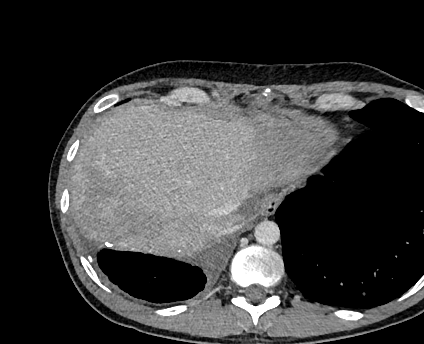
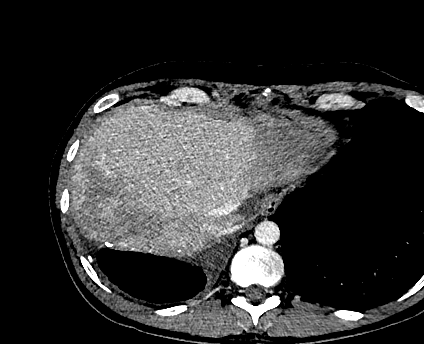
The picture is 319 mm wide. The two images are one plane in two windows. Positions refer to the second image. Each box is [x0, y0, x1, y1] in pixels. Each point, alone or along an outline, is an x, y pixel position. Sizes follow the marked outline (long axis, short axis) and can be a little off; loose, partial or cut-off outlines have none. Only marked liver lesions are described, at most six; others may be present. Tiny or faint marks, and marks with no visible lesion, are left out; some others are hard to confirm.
CT abdomen, portal venous phase, axial image, soft-tissue window, then liver window.
Findings: One marked liver lesion appears as two separate parts on this slice. (1a) Hypoattenuating part in the right liver lobe, posteriorly, at (136, 223). (1b) Faintly hypoattenuating part in the right liver lobe, at (98, 191). Part 1a measures about 65 HU against about 85 HU in the liver around it.